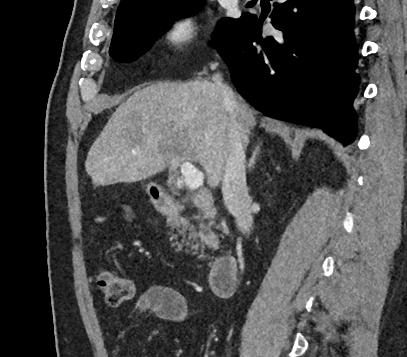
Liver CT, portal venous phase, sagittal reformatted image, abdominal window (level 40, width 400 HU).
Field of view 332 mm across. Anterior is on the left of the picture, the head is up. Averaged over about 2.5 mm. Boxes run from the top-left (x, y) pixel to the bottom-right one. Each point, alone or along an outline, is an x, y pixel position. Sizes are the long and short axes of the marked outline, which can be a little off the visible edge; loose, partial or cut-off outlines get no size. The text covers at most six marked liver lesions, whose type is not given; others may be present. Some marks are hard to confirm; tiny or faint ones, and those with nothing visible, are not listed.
There is a large hypoattenuating mass lesion mainly in the left lobe. Its attenuation is about 65 HU; the adjacent liver is about 85 HU. Location on the image: (165, 141).